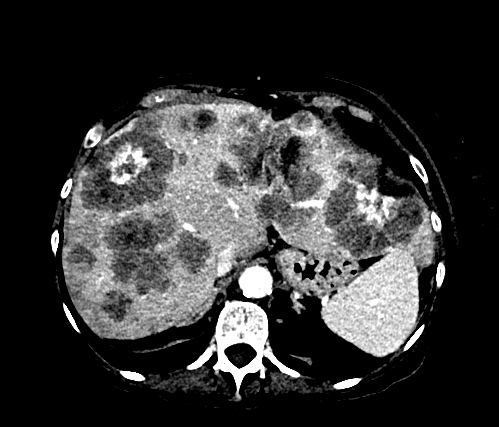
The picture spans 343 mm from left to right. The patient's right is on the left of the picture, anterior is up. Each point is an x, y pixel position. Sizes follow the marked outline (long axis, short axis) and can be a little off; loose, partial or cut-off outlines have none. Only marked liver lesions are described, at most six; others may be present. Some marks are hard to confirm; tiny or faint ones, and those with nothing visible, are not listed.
CT abdomen, transverse slice, liver window.
FINDINGS: There are six marked areas on this slice; they are parts of two liver lesions. (1a) Large hypoattenuating part mainly in the left lobe, at (273, 162). (1b) Heterogeneous part, 78 by 55 mm, in the liver, at (130, 170). (1c) 75 by 56 mm hypoattenuating part mostly in the right hepatic lobe, at (143, 250). (1d) Rounded hypoattenuating part, 22 by 21 mm, in the right lobe, posteriorly, at (117, 305). (1e) Hypoattenuating part, 26 by 16 mm, in the left lobe, at (201, 121). (2) Hypoattenuating lesion, 20 by 15 mm, in the right lobe, at (81, 256). Part 1a is hypoattenuating to the liver parenchyma by about 50 HU (90 versus 140 HU). It is heterogeneous, ranging from about 35 to 155 HU. It could be a cluster of lesions or two adjacent lesions that have merged.
Summary: Multiple liver lesions in both lobes.